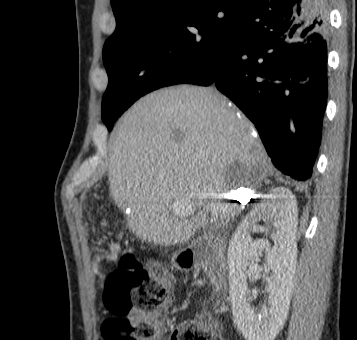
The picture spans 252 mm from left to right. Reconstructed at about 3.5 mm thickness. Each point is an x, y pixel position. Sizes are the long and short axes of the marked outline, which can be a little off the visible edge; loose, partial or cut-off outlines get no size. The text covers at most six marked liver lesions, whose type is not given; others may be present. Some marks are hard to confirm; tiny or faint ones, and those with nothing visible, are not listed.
Liver CT with intravenous contrast, portal venous phase, sagittal reformatted image, abdominal window (level 50, width 400 HU).
Findings: This plane shows two marked liver lesions. (1) 29 x 20 mm hypoattenuating, poorly enhancing lesion in the liver, at (238, 173). (2) 11 x 10 mm round hypoattenuating, poorly enhancing lesion in the liver, at (177, 135). Lesion 1's attenuation is about 40 HU; the adjacent liver is about 90 HU.
Summary: Multiple liver lesions, up to 2.9 cm here.